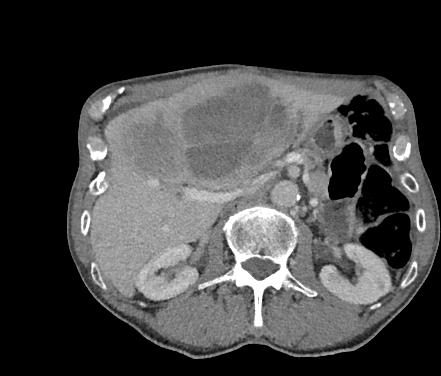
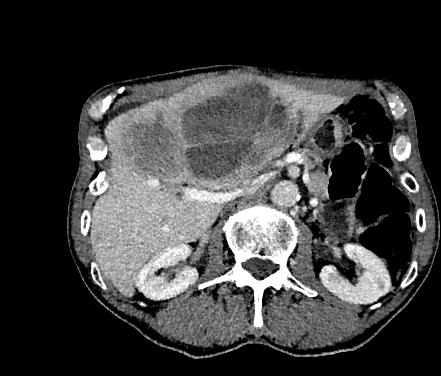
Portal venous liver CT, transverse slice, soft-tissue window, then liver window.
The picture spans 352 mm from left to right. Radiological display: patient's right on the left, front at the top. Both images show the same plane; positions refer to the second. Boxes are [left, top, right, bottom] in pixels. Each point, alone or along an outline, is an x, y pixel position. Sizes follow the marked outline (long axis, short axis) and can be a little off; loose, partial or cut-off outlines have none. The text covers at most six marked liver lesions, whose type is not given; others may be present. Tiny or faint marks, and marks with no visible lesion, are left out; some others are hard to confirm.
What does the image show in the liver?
Large poorly enhancing, hypoattenuating mass in the liver.
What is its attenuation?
It measures about 50 HU against about 85 HU in the liver around it. It may consist of adjoining lesions.
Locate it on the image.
Location on the image: (220, 135).